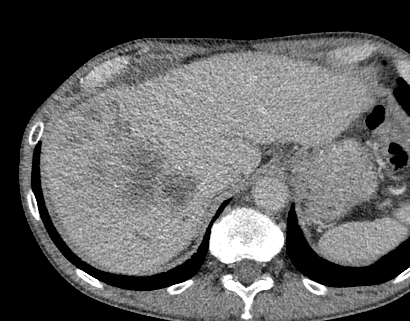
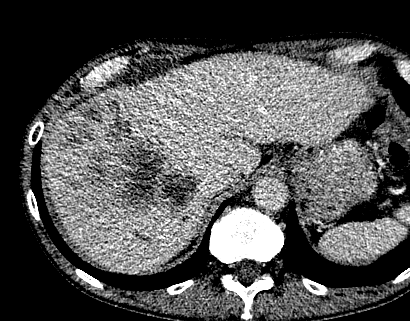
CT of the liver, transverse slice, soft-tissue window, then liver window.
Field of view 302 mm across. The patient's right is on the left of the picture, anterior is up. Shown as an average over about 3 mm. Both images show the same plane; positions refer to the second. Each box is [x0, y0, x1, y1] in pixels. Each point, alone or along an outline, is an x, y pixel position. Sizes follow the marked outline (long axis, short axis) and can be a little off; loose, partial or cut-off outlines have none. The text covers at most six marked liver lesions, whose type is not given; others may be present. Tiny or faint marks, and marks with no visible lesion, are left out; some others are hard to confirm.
- Findings: This slice shows three marked areas that join into one lesion outside it. (1a) Lobulated hypoattenuating part, 7.5 x 4.6 cm overall, mostly in the right hepatic lobe, outline 141,144 163,158 164,171 179,172 195,178 195,191 185,205 171,207 162,201 144,207 128,205 119,200 117,190 109,181 103,178 98,179 99,174 96,169 110,171 120,163 121,156 130,146. (1b) Hypoattenuating part in the right hepatic lobe, at (93, 113). (1c) Mildly hypoattenuating part, in the right lobe, at (82, 133).
- Appearance: Part 1a is hypoattenuating to the liver parenchyma by about 40 HU (45 versus 85 HU). Its outline is notched, as when neighboring lesions touch.